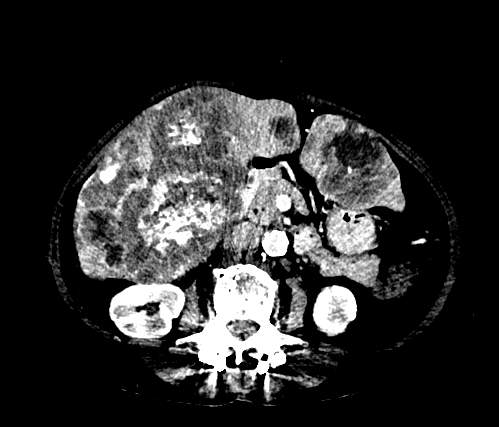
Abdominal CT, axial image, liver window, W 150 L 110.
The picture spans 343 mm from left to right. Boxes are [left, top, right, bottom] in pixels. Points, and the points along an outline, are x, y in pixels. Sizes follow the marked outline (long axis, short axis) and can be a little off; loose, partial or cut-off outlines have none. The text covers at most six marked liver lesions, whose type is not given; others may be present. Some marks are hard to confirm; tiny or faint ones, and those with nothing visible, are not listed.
{"findings": "This slice shows three marked areas that join into one lesion outside it. (1a) Heterogeneous part, 14.4 x 10.3 cm, in the liver, within [83, 82, 245, 283]. (1b) Rounded hypoattenuating part, 5.7 x 5.1 cm, in the left hepatic lobe, within [320, 125, 397, 207]. (1c) 2.4 x 1.8 cm oval hypoattenuating part in the left hepatic lobe, within [270, 115, 296, 147].", "appearance": "A markedly hyperattenuating focus of over 300 HU lies within part 1a at (109, 174)."}